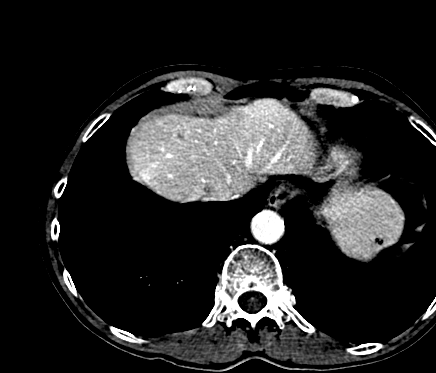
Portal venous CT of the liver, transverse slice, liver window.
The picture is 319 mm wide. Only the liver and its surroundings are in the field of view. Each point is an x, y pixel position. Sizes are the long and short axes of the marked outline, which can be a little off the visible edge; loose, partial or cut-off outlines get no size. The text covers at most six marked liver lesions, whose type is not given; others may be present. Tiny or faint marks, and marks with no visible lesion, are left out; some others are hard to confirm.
{"findings": "This slice shows a hypoattenuating lesion in the liver, about 0.7 x 0.5 cm. At this size it is too small to characterize.", "position": "(207, 189).", "impression": "Hypoattenuating lesion in the liver, 7 mm on this slice."}